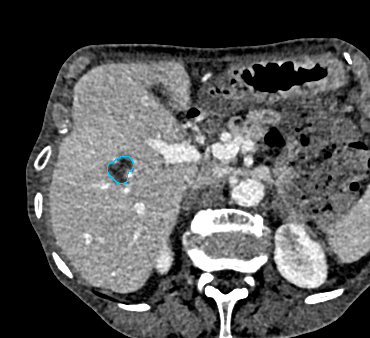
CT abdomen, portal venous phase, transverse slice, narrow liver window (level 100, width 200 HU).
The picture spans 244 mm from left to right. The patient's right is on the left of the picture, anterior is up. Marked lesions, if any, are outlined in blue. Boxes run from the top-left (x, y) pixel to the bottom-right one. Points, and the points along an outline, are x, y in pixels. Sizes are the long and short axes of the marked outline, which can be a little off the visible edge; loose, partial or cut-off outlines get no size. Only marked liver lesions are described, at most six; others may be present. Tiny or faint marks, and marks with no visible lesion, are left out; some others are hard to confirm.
An oval poorly enhancing, hypoattenuating focal lesion is seen in the right lobe; it measures about 1.8 x 1.4 cm on this slice. It is hypoattenuating to the liver parenchyma by about 80 HU (45 versus 125 HU). It is well circumscribed.